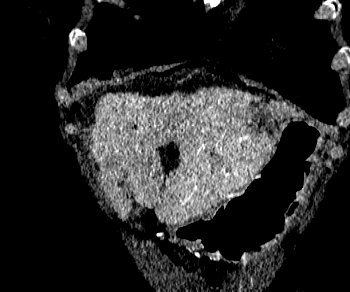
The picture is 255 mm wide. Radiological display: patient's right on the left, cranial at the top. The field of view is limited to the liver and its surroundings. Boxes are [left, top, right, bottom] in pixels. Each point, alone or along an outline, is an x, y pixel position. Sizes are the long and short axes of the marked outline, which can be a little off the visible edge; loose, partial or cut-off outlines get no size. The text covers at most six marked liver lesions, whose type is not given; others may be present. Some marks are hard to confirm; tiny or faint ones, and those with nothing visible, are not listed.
CT abdomen, portal venous phase, coronal reformatted image, liver window.
{"findings": "Two marked liver lesions are seen on this plane. (1) 30 by 22 mm oval hypoattenuating lesion in the left lobe, outline 256,99 263,100 267,106 273,108 279,114 280,122 278,128 272,135 256,132 251,125 253,111 250,103 252,100. (2) 4 mm hypoattenuating focal lesion in the liver, outline 132,125 136,125 136,128 132,128. Lesion 2 is too small to characterize.", "appearance": "Lesion 1 measures about 80 HU against about 115 HU in the liver around it.", "impression": "Two liver lesions, the largest 3.0 cm on this plane."}